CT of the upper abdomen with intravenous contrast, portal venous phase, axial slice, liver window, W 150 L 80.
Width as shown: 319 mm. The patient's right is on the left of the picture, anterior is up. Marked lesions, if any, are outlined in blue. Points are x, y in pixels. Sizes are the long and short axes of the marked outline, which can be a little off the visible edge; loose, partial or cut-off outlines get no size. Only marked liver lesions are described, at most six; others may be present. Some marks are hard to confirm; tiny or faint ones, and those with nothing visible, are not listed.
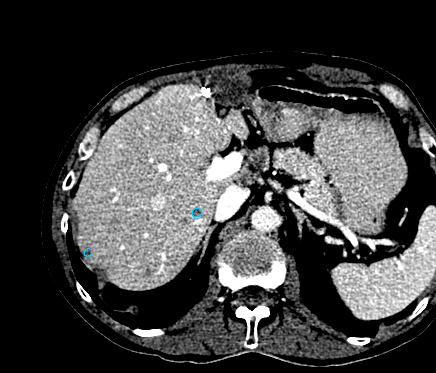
Description: This slice shows two marked liver lesions. (1) Hypoattenuating lesion, 6 mm, in the liver, at (196, 212). (2) 5 mm hypoattenuating focal lesion in the right liver lobe, at (87, 252). At this size, both are too small to characterize.
Conclusion: Multiple liver lesions, up to 6 mm here.